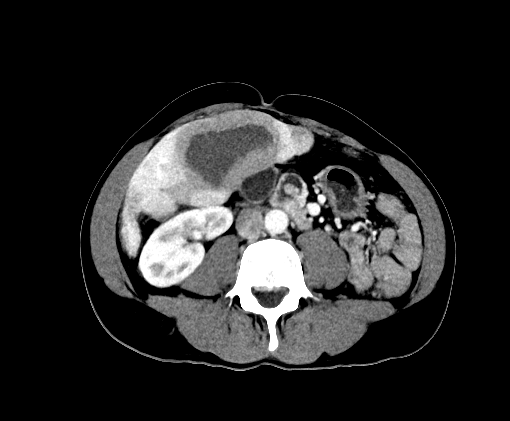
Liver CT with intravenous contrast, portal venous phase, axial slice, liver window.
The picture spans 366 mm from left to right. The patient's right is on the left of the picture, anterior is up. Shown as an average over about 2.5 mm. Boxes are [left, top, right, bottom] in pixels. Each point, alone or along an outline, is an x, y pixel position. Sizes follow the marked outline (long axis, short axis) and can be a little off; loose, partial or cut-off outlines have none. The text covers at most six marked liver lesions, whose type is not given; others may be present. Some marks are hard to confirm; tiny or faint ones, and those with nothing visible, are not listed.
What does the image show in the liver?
A large hypoattenuating lesion is seen in the liver.
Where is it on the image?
Position: (211, 153).